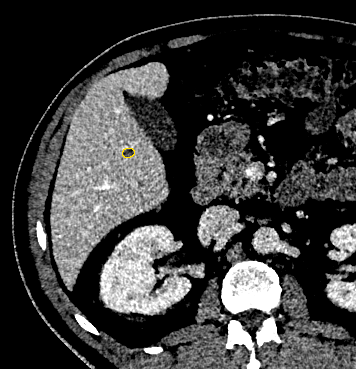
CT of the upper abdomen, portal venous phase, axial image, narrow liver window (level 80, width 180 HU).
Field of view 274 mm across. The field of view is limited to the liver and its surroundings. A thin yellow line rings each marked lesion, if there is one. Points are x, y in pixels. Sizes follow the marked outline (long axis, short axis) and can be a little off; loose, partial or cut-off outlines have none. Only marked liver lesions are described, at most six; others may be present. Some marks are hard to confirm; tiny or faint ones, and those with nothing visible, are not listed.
On this image: Hypoattenuating lesion in the right liver lobe, about 8 x 6 mm. At this size it is too small to characterize.
Summary: Hypoattenuating lesion, 8 mm, in the right liver lobe.